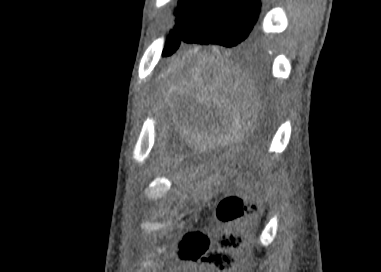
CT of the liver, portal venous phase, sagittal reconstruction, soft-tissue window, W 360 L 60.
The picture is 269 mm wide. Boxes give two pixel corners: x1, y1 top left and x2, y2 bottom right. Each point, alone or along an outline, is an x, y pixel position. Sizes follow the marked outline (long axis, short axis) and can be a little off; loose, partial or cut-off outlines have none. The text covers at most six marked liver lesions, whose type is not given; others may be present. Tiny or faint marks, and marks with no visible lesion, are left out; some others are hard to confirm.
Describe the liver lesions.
Ovoid hypoattenuating lesion in the right hepatic lobe, about 47 x 26 mm.
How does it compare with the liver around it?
It is hypoattenuating to the liver parenchyma by about 25 HU (40 versus 65 HU).
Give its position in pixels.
Outline: 176,92 189,93 190,95 196,96 200,100 207,100 208,102 215,103 216,105 226,109 232,117 232,121 227,131 219,136 210,136 186,131 185,129 181,128 172,115 169,104 171,96.